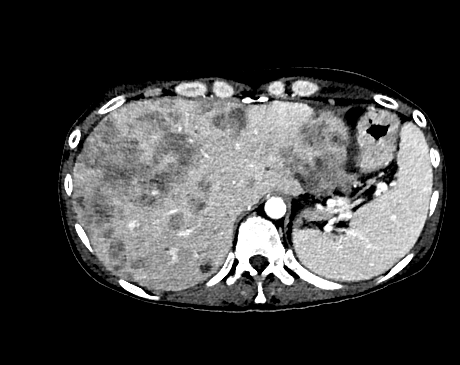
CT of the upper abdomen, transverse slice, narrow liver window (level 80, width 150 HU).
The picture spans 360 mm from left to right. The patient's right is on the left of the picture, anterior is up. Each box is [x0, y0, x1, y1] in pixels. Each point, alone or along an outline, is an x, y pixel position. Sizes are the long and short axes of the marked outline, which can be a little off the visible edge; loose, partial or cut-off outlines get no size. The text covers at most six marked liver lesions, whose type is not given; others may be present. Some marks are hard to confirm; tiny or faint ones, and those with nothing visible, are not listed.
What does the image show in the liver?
This slice shows at least eight marked areas, which belong to at least seven liver lesions. (1a) Large hypoattenuating part mostly in the right hepatic lobe, at (157, 161). (2) 58 x 52 mm hypoattenuating mass lesion mainly in the left lobe, within [280, 115, 348, 189]. (3) Hypoattenuating lesion, 28 x 23 mm, mostly in the left hepatic lobe, within [211, 107, 246, 137]. (1b) Hypoattenuating part in the right liver lobe, toward the back, 34 x 17 mm overall, outline 112,240 118,240 123,243 126,256 130,262 138,259 143,259 146,261 147,265 145,267 134,267 128,262 120,267 115,267 108,256 108,249. (4) Hypoattenuating lesion, 26 x 14 mm, mostly in the right hepatic lobe, within [189, 180, 210, 210]. (5) 12 x 10 mm hypoattenuating focal lesion in the right hepatic lobe, within [170, 214, 181, 228].
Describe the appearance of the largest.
Part 1a's attenuation is about 80 HU; the adjacent liver is about 105 HU. It could be a cluster of lesions or two adjacent lesions that have merged.